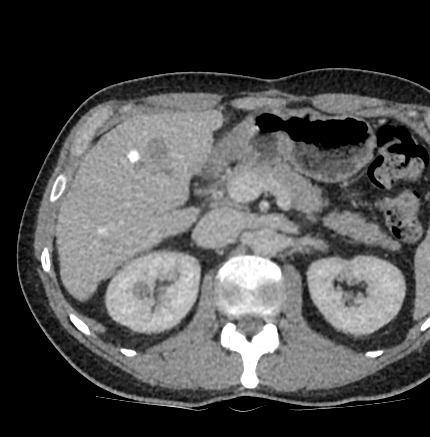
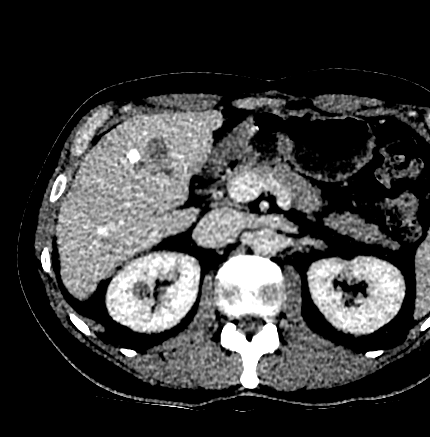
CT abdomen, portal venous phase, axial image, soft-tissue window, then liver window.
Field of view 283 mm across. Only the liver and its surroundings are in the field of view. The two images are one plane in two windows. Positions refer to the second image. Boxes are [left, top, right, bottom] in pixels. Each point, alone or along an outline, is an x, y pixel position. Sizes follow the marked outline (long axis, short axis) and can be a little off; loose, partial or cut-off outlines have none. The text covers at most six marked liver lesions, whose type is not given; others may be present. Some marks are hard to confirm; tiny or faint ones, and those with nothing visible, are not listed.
On this image: One marked liver lesion appears as two separate parts on this slice. (1a) 27 x 17 mm ovoid hypoattenuating part in the liver, within [144, 138, 172, 175]. (1b) Markedly hyperattenuating part, 8 mm, in the right liver lobe, within [128, 150, 139, 161]. Part 1a is hypoattenuating to the liver parenchyma by about 35 HU (70 versus 105 HU).